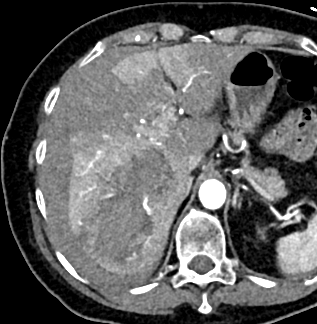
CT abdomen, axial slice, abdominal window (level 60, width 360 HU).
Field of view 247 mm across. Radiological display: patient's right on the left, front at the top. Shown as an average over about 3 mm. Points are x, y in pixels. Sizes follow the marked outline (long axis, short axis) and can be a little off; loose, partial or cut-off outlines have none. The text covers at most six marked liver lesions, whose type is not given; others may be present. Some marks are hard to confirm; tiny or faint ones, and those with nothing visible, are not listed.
On this image: A large lesion is seen mostly in the right hepatic lobe. Its attenuation is heterogeneous, from about 40 to 95 HU. It could be a cluster of lesions or two adjacent lesions that have merged. Location on the image: (117, 224).
IMPRESSION: Large lesion mostly in the right hepatic lobe on this slice.